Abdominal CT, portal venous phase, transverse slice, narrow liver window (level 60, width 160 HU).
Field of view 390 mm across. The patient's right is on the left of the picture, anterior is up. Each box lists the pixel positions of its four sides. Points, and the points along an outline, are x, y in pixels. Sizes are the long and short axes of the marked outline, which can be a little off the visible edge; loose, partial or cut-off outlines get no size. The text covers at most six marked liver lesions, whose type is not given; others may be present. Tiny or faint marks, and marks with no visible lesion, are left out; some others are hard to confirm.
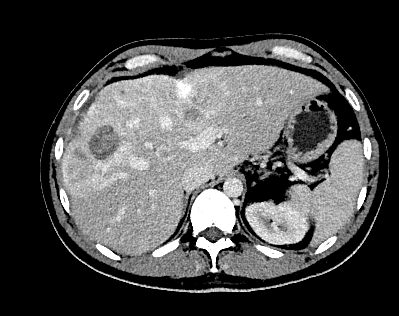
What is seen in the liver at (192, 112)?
Hypoattenuating lesion mostly in the left hepatic lobe. This slice passes near its lower end. It measures about 75 HU against about 95 HU in the liver around it.
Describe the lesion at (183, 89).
Hyperattenuating lesion in the left hepatic lobe. This slice passes near its lower end. Its attenuation is about 145 HU; the adjacent liver is about 95 HU.
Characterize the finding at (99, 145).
Large lesion with heterogeneous enhancement in the right liver lobe. This slice passes near its lower end. It ranges from about 45 to 105 HU.